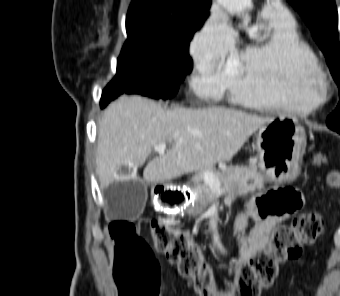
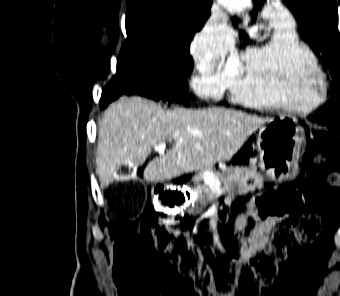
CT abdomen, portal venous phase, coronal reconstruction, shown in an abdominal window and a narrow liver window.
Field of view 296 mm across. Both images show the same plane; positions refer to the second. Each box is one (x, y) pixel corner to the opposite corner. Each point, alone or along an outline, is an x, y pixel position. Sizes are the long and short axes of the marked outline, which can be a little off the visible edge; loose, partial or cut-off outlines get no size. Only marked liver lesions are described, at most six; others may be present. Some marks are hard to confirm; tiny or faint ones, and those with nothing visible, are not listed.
- Findings: There is a hypoattenuating, poorly enhancing lesion in the right hepatic lobe, measuring about 15 x 12 mm.
- Appearance: It is hypoattenuating to the liver parenchyma by about 65 HU (55 versus 120 HU). It is well defined.
- Position: Its edge follows 122,163 125,163 126,165 130,165 130,167 132,168 132,171 129,174 129,176 118,176 118,174 116,173 117,165 121,165.
- Impression: Hypoattenuating, poorly enhancing lesion, 1.5 cm, in the right hepatic lobe.